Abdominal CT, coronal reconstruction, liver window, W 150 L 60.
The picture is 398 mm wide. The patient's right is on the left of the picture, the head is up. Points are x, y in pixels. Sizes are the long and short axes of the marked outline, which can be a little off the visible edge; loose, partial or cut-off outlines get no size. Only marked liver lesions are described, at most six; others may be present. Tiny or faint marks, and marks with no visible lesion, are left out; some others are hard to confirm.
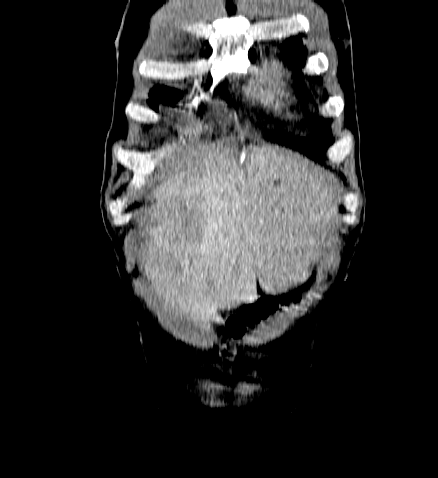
- Findings: Two marked liver lesions are seen on this plane. (1) Faintly hypoattenuating mass lesion, in the left hepatic lobe, at (193, 221). (2) Hypoattenuating focal lesion, 6 x 4 mm, in the left hepatic lobe, at (274, 182). At this size, lesion 2 is too small to characterize.
- Appearance: Lesion 1's attenuation is about 75 HU; the adjacent liver is about 85 HU.
- Impression: Two liver lesions in the left lobe on this plane.